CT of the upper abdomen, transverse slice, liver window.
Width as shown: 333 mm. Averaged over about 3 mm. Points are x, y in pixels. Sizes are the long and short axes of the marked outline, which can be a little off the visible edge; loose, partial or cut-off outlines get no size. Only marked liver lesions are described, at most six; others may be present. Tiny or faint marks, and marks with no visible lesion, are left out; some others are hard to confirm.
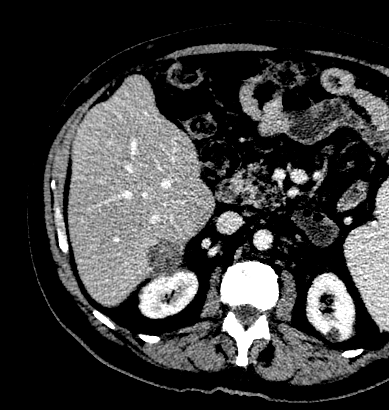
Findings: This slice shows a hypoattenuating mass in the right lobe, about 32 x 29 mm. It is hypoattenuating to the liver parenchyma by about 40 HU (35 versus 75 HU).
Summary: Hypoattenuating mass in the right lobe, up to 3.2 cm here.